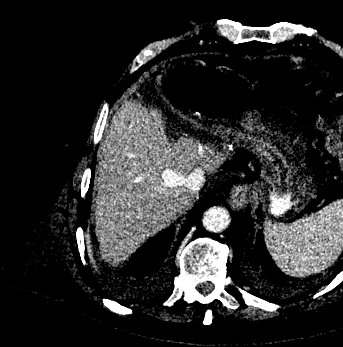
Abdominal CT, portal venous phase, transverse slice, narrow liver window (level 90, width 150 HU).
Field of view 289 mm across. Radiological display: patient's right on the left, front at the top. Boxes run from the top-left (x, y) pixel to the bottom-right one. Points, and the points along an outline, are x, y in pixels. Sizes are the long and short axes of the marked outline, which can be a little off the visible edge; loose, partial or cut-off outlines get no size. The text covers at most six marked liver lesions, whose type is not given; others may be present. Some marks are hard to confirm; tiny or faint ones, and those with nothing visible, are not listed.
FINDINGS: No liver lesion is outlined on this slice. Liver attenuation is about 95 HU.